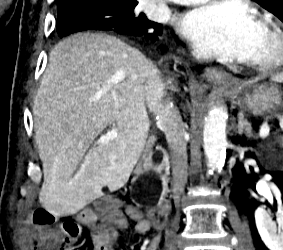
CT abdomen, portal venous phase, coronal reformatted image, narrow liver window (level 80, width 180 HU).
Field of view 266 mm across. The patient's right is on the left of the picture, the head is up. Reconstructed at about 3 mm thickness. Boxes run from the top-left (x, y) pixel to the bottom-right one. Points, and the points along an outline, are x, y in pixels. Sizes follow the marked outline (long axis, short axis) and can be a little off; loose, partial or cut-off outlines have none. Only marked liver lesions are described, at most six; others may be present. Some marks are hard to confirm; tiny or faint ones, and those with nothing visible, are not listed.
There is a hypoattenuating lesion in the right hepatic lobe, measuring about 0.8 cm. It is too small to characterize. Its edge follows 105,185 108,187 107,193 102,192 102,187.